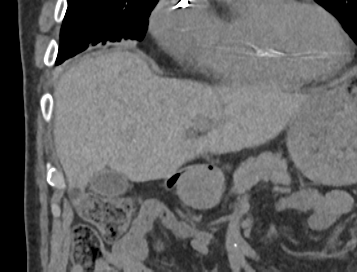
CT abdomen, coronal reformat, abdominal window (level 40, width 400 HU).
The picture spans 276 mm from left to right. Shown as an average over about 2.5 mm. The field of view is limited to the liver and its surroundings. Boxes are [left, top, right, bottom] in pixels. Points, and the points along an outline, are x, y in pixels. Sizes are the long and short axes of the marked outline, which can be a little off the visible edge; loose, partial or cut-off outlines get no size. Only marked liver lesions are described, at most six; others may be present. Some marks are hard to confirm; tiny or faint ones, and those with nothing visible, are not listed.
Rounded hypoattenuating lesion in the right liver lobe, abutting the liver capsule, about 10 x 9 mm. It measures about 0 HU against about 50 HU in the liver around it. Its edge follows 72,187 79,187 81,191 79,197 72,198 70,196 70,190.